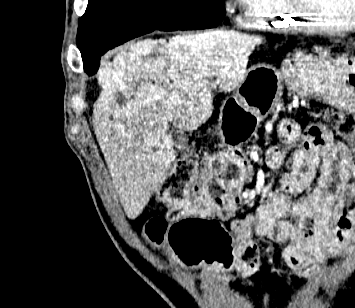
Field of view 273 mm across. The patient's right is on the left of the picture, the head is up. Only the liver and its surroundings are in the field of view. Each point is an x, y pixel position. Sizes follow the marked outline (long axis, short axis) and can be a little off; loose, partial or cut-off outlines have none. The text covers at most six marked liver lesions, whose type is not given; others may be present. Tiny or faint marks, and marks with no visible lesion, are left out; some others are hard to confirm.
Abdominal CT, portal venous phase, coronal reconstruction, narrow liver window (level 50, width 180 HU).
{"findings": "Three marked liver lesions are seen on this plane. (1) Lesion, in the liver, at (150, 73). (2) Hyperattenuating focal lesion in the liver, at (159, 148). (3) Hypoattenuating lesion in the right hepatic lobe, at (120, 98).", "appearance": "Lesion 1 enhances unevenly, from about 50 to 110 HU.", "impression": "Multiple liver lesions."}